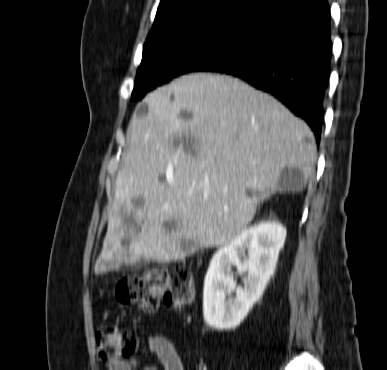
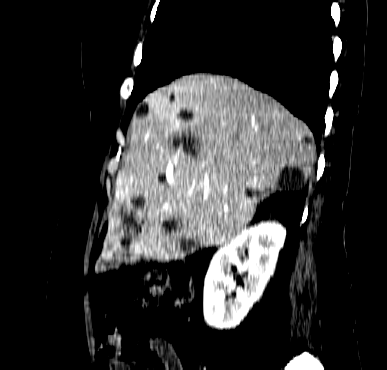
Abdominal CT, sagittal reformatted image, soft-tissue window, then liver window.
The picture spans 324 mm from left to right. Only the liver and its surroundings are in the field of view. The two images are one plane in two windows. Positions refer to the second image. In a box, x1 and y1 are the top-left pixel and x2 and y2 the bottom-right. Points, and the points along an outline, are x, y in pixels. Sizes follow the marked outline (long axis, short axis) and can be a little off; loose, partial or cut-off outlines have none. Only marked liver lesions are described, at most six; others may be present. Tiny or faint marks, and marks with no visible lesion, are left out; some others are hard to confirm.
- Findings: This plane shows at least nine marked areas, which belong to at least eight liver lesions. (1a) Hypoattenuating part, in the liver, at (130, 225). (2) Hypoattenuating lesion, in the right hepatic lobe, posteriorly, subcapsular, at (291, 179). Only its margin lies in this plane. (1b) Hypoattenuating part, in the right hepatic lobe, at (172, 227). (3) Hypoattenuating lesion, 2.8 x 2.0 cm, in the right liver lobe, within x1=169 y1=128 x2=200 y2=157. (4) Hypoattenuating lesion, 1.6 x 1.1 cm, in the liver, within x1=135 y1=101 x2=147 y2=118. (5) Hypoattenuating focal lesion, in the right lobe, at (185, 115). This plane passes near its edge.
- Appearance: Part 1a's attenuation is about 50 HU; the adjacent liver is about 110 HU. Its attenuation is heterogeneous, from about 25 to 80 HU. It may consist of adjoining lesions.
- Impression: Multiple liver lesions. All are hypoattenuating to the liver.